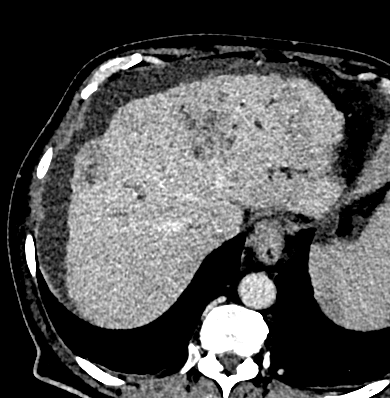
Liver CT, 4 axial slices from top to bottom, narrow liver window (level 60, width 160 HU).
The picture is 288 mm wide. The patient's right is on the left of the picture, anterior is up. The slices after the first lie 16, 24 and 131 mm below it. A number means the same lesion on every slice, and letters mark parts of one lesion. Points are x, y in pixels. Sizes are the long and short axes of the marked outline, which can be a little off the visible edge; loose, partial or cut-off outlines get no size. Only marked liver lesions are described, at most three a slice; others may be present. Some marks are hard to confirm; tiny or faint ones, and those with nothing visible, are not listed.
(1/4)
This slice shows two marked liver lesions. (1) Hypoattenuating mass, in the left hepatic lobe, at (208, 135). (2) Ovoid hypoattenuating mass lesion, 32 by 18 mm, in the right liver lobe, at (94, 168). Lesion 1's attenuation is about 70 HU; the adjacent liver is about 90 HU.
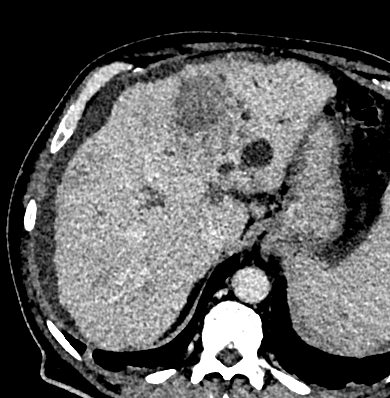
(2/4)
This slice shows at least two marked liver lesions. (1) Large hypoattenuating lesion in the left liver lobe, at (206, 115). (3) Round hypoattenuating focal lesion, 25 by 21 mm, in the left liver lobe, at (257, 154). Lesion 1 measures about 60 HU against about 80 HU in the liver around it.
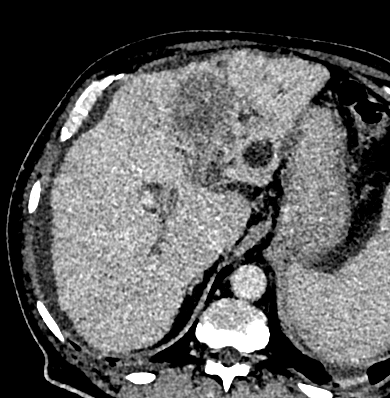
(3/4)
This slice shows at least two marked liver lesions. (1) Large hypoattenuating lesion in the left liver lobe, at (205, 109). (3) Rounded hypoattenuating lesion, 24 by 21 mm, in the left hepatic lobe, at (258, 154). Lesion 1 measures about 55 HU against about 80 HU in the liver around it.
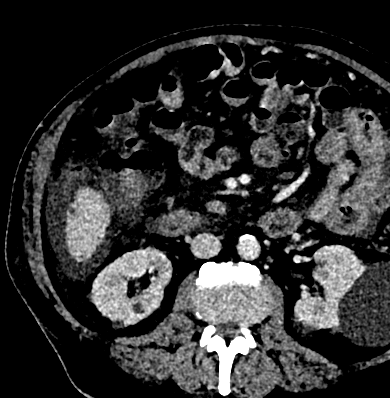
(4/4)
(4) A hypoattenuating focal lesion is seen in the right hepatic lobe; it measures about 5 mm on this slice. It is too small to characterize. It lies at (72, 211).
IMPRESSION: These slices show four marked liver lesions in both lobes.